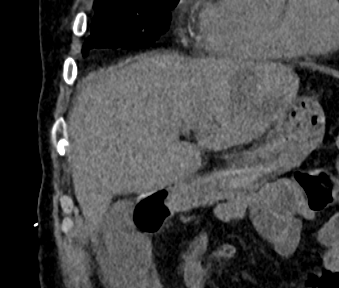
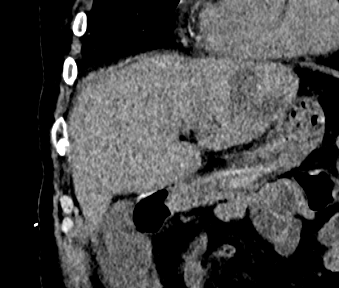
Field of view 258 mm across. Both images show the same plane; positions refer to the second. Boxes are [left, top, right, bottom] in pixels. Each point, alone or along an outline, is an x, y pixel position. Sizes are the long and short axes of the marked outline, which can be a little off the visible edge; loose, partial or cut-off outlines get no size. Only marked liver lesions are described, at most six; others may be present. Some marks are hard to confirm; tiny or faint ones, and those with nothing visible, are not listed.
CT abdomen, coronal reconstruction, shown in an abdominal window and a narrow liver window.
Description: There is a lobulated lesion in the left liver lobe. Its outline is notched, as when neighboring lesions touch. It lies at (246, 99).
IMPRESSION: Lobulated lesion in the left liver lobe on this plane.